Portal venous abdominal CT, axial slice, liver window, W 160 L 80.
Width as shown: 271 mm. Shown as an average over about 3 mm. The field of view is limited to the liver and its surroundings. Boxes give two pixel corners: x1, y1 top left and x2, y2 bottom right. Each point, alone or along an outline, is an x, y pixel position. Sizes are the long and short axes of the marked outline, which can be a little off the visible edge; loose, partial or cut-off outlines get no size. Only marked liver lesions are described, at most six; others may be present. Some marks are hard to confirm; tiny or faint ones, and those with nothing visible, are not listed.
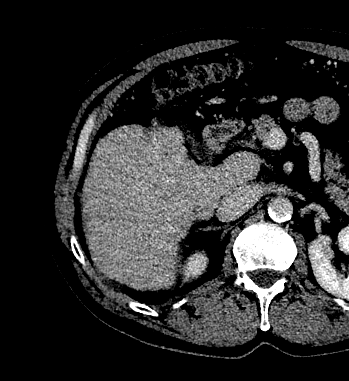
FINDINGS: No liver lesion is outlined on this slice.